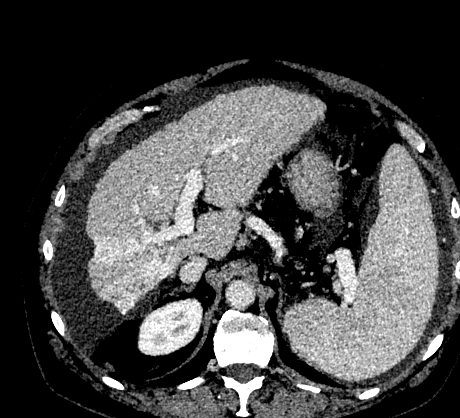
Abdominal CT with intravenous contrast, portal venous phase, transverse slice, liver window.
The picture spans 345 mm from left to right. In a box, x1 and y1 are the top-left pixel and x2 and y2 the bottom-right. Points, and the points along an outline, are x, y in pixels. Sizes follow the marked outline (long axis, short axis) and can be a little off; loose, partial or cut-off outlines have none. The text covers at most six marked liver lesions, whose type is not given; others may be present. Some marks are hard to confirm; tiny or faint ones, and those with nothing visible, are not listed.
- Findings: This slice shows a hypoattenuating lesion in the right liver lobe, toward the back. It is larger on the slices above.
- Position: (140, 288).
- Impression: Hypoattenuating lesion in the right liver lobe on this slice.